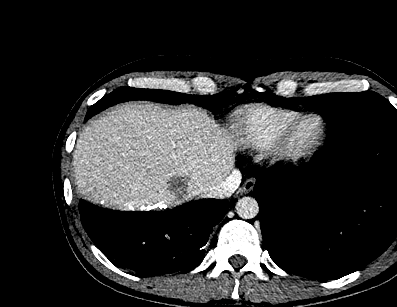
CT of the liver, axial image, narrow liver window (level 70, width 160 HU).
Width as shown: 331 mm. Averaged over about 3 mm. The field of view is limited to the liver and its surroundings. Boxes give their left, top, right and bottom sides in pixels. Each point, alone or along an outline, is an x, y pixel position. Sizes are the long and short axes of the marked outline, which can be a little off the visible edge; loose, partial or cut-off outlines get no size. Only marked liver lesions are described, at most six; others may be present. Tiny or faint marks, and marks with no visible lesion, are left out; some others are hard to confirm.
{"findings": "This slice shows a round hypoattenuating lesion mainly in the right lobe, about 2.0 x 1.8 cm.", "appearance": "Its attenuation is about 55 HU; the adjacent liver is about 100 HU.", "position": "Its edge follows (173, 176) (182, 176) (187, 178) (187, 192) (181, 198) (176, 197) (168, 188) (167, 182).", "impression": "Round hypoattenuating lesion, 2.0 cm, mainly in the right lobe."}